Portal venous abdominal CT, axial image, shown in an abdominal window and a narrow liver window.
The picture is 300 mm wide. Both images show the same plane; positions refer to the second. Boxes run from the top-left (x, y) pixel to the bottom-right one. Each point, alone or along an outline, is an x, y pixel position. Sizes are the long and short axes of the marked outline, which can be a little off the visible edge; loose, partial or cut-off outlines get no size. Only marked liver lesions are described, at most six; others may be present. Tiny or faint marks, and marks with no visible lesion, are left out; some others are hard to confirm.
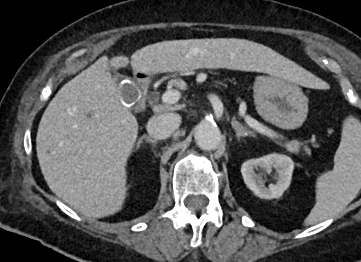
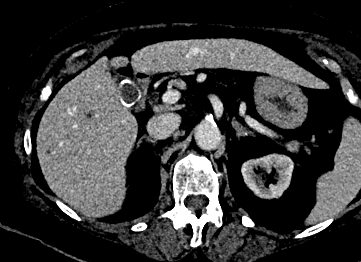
This slice shows a hypoattenuating focal lesion in the right hepatic lobe, about 6 by 4 mm. Position: (87, 112) to (92, 117).